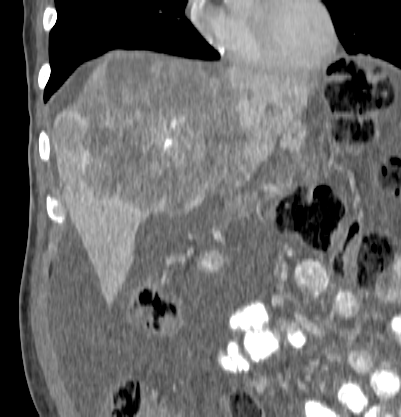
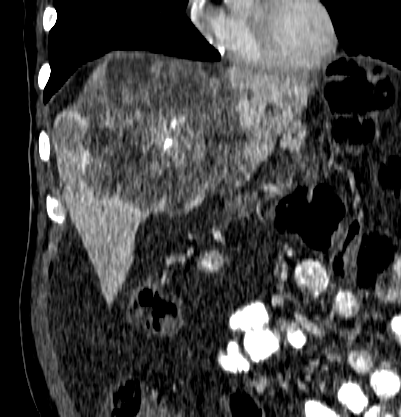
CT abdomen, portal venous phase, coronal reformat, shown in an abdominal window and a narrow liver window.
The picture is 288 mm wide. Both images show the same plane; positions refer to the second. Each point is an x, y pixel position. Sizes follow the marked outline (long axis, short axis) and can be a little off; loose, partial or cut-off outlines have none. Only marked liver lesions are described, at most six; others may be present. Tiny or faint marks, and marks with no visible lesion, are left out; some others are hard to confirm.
Description: There is a large lobulated hypoattenuating lesion in the liver. Its attenuation is about 55 HU; the adjacent liver is about 100 HU. It enhances only in part, measuring from about 30 to 85 HU. Its outline is notched, as when neighboring lesions touch. Location on the image: (136, 90).
Conclusion: Large lobulated hypoattenuating lesion in the liver on this plane.